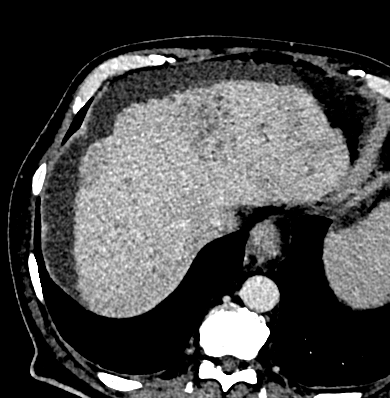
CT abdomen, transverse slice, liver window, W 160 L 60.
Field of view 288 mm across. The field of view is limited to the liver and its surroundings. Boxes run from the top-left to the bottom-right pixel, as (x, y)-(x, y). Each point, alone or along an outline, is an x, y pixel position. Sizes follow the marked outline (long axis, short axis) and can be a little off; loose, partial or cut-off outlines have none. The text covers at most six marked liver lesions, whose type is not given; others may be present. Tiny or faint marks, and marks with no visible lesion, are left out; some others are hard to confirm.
- Findings: This slice shows a faintly hypoattenuating lesion in the left hepatic lobe. This slice passes near its upper end.
- Appearance: Its attenuation is about 70 HU; the adjacent liver is about 85 HU.
- Position: It lies at (205, 133).
- Impression: Faintly hypoattenuating lesion in the left hepatic lobe on this slice.